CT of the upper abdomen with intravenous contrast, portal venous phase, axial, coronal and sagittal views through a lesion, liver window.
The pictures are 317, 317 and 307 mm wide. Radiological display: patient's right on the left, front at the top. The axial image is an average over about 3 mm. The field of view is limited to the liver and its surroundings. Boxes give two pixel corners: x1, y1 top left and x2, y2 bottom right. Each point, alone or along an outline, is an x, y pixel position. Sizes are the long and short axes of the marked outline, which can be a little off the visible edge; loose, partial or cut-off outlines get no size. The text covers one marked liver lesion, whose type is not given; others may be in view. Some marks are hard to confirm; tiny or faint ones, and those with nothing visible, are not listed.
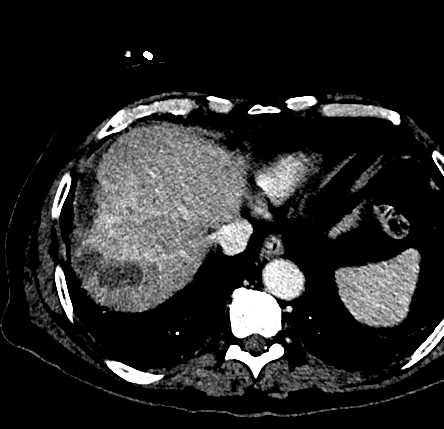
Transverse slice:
There is a poorly enhancing, hypoattenuating mass in the right lobe, measuring about 51 x 21 mm. It is hypoattenuating to the liver parenchyma by about 40 HU (40 versus 80 HU). Location on the image: x1=74 y1=247 x2=142 y2=289.
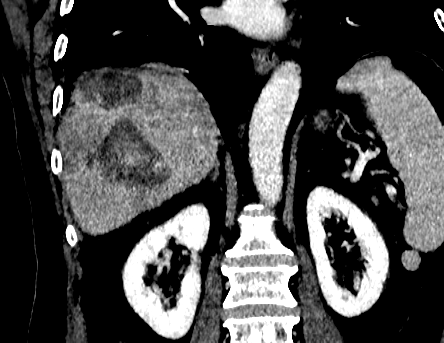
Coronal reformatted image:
48 x 30 mm. It lies within x1=75 y1=67 x2=141 y2=108.
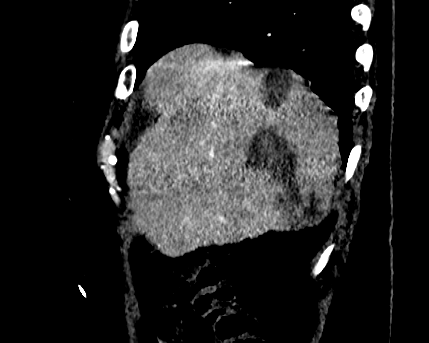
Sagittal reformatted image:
32 x 21 mm. It lies within x1=261 y1=66 x2=291 y2=108.
IMPRESSION: The lesion has a longest axial diameter of 51 mm over all slices, spans 31 mm from top to bottom and holds about 19 mL.